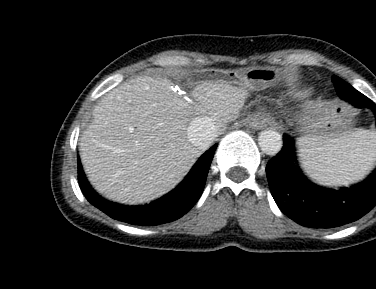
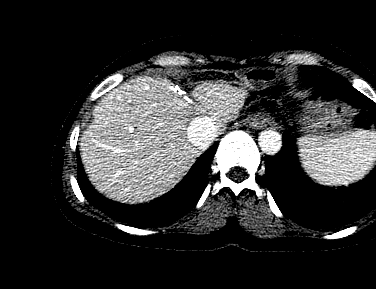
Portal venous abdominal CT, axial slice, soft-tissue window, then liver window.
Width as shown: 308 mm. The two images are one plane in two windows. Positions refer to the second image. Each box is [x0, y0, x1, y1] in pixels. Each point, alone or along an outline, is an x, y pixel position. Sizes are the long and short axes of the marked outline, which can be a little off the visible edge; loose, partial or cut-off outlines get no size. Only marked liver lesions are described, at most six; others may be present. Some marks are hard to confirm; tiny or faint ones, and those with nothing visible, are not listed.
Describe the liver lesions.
Hypoattenuating lesion in the right hepatic lobe.
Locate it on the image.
Position: (87, 118).